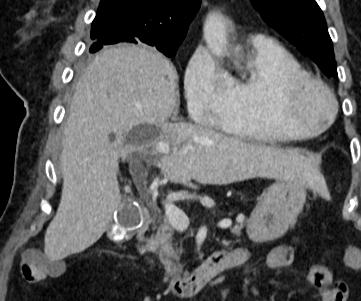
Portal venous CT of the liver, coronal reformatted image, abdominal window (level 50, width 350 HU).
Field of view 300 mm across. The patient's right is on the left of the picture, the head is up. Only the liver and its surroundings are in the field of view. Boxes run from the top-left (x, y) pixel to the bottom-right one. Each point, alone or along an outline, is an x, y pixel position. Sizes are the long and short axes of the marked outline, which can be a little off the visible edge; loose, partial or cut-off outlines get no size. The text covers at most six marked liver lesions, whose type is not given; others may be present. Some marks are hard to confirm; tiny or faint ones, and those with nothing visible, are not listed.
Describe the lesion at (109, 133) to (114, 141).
Hypoattenuating focal lesion in the right hepatic lobe, about 7 x 5 mm.
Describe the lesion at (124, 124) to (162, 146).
Ovoid hypoattenuating lesion in the liver, about 34 x 20 mm. Its attenuation is about 20 HU; the adjacent liver is about 80 HU. It is well defined.